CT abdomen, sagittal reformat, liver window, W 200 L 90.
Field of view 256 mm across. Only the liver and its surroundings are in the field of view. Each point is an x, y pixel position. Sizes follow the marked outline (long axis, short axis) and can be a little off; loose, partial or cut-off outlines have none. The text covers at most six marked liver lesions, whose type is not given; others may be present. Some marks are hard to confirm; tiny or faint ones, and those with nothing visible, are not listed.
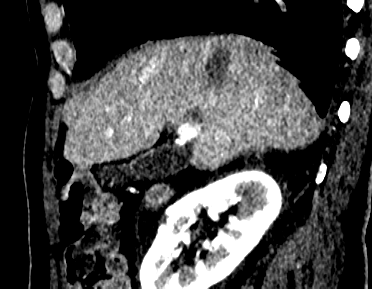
- Findings: Two marked liver lesions are seen on this plane. (1) 31 x 16 mm hypoattenuating mass lesion in the right liver lobe, at (217, 67). (2) 12 x 9 mm ovoid hypoattenuating focal lesion in the right hepatic lobe, at (195, 115).
- Appearance: Lesion 1 measures about 50 HU against about 105 HU in the liver around it.
- Impression: Two liver lesions in the right lobe, the largest 3.1 cm on this plane.